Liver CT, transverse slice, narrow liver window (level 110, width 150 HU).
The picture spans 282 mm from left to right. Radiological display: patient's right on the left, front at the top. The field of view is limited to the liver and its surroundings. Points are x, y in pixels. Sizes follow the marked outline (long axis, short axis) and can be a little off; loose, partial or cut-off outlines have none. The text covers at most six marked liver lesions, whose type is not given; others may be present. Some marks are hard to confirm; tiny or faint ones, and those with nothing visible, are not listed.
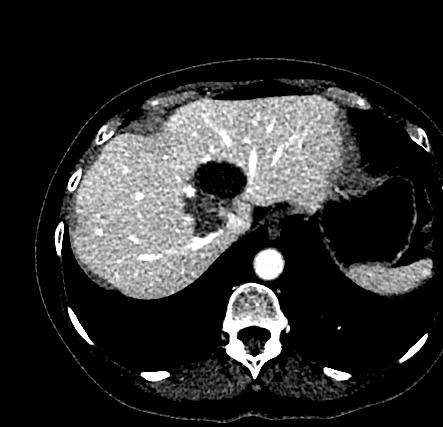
- Findings: This slice shows a hypoattenuating lesion in the liver, about 50 x 32 mm.
- Appearance: Its attenuation is about 40 HU; the adjacent liver is about 140 HU. It is heterogeneous. Its margin is well defined.
- Impression: Hypoattenuating lesion, 5.0 cm, in the liver.